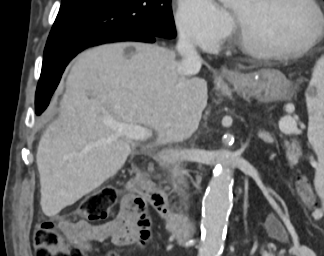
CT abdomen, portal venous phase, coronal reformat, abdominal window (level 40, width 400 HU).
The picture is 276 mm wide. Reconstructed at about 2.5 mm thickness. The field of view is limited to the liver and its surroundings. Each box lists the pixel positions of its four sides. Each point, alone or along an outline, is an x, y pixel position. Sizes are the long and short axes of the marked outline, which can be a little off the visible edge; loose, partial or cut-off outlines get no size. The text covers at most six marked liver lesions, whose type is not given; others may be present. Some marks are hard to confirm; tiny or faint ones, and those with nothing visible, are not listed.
This plane shows a hypoattenuating lesion in the liver, about 13 by 10 mm. Its attenuation is about 20 HU; the adjacent liver is about 95 HU. Its margin is well defined. Its edge follows (127, 46) (133, 46) (135, 48) (135, 53) (129, 59) (125, 58) (123, 55) (124, 48).